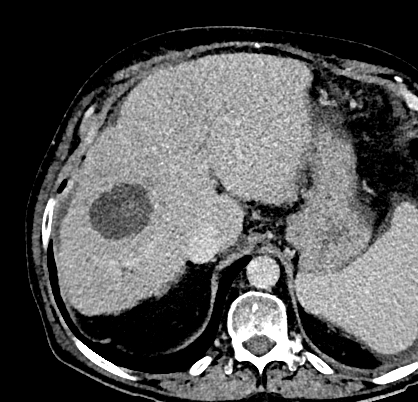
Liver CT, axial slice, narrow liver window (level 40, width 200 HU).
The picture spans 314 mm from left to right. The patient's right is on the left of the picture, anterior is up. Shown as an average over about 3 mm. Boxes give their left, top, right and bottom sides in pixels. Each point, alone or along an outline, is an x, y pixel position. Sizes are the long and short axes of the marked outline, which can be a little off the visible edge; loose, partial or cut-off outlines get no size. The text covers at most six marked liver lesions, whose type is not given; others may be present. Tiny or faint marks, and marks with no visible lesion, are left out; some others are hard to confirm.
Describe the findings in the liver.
There is a hypoattenuating lesion in the right lobe, measuring about 49 by 40 mm.
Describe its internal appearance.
It measures about 10 HU against about 65 HU in the liver around it.
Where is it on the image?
Outline: (121, 184) (138, 185) (142, 187) (147, 192) (152, 209) (146, 225) (139, 232) (118, 239) (107, 238) (93, 228) (90, 221) (89, 210) (92, 203) (101, 193) (109, 190) (115, 185).